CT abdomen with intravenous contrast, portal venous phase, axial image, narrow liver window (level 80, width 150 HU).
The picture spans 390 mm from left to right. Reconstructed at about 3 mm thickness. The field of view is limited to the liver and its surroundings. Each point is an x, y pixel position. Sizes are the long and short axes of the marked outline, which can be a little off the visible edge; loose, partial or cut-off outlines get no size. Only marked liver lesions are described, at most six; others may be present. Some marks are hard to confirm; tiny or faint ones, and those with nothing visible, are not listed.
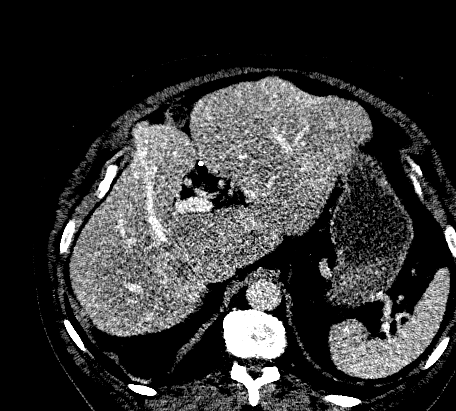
Two marked liver lesions are seen on this slice. (1) Hypoattenuating lesion, mostly in the right hepatic lobe, at (179, 271). (2) Slightly hypoattenuating lesion, in the liver, at (239, 256). It is larger on the slices above. Lesion 1's attenuation is about 65 HU; the adjacent liver is about 90 HU.